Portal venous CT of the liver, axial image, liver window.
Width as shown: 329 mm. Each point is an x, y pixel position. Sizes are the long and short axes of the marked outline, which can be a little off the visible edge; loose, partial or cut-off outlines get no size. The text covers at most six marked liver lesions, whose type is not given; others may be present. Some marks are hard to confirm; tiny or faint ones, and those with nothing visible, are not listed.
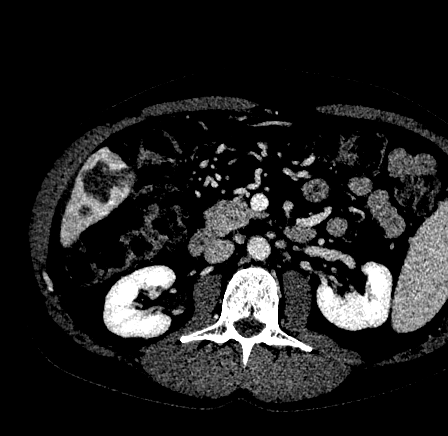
One marked liver lesion appears as two separate parts on this slice. (1a) Round hypoattenuating, poorly enhancing part in the right lobe, at (100, 181). This slice passes near its lower end. (1b) Hypoattenuating part, in the right liver lobe, at (85, 211). This slice passes near its lower end. Part 1a is hypoattenuating to the liver parenchyma by about 70 HU (45 versus 115 HU). It is well circumscribed.